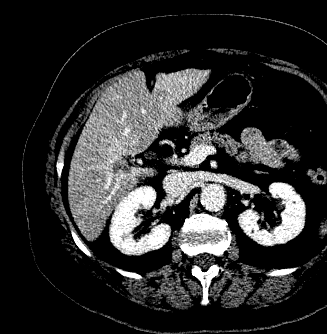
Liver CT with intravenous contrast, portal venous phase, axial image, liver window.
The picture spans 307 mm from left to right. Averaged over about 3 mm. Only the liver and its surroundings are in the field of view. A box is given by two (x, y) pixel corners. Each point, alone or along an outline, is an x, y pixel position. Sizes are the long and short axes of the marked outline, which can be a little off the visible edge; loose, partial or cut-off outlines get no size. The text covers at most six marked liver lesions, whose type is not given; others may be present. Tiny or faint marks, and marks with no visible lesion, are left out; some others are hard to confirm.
This slice shows a poorly enhancing, hypoattenuating focal lesion in the right liver lobe, about 1.5 x 1.0 cm. Its attenuation is about 50 HU; the adjacent liver is about 100 HU. Outline: (116, 162) (125, 163) (128, 170) (126, 171) (125, 170) (114, 171) (113, 166).